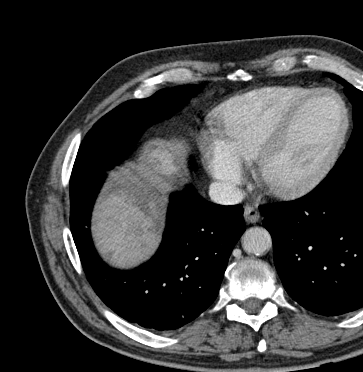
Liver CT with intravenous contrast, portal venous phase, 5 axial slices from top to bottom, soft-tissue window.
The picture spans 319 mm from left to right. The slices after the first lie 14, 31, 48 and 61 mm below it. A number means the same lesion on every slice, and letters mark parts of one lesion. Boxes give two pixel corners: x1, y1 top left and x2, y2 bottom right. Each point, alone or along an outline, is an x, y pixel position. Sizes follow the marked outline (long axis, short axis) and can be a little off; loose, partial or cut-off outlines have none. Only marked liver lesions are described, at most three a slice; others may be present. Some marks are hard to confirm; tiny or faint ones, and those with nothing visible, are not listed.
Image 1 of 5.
(1) There is a poorly enhancing, hypoattenuating mass lesion in the right liver lobe. This slice passes near its upper end. It measures about 35 HU against about 80 HU in the liver around it. Position: (145, 186).
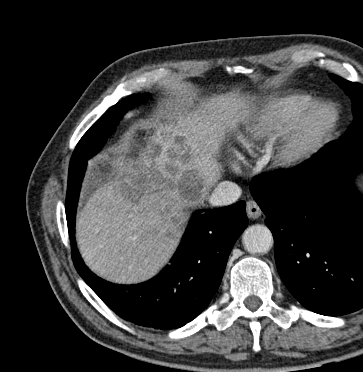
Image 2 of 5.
This slice shows at least two marked liver lesions. (1) Large lobulated hypoattenuating lesion, mostly in the right hepatic lobe, at (133, 175). (2) 6 mm hypoattenuating focal lesion in the right lobe, within x1=166 y1=232 x2=171 y2=236. At this size, lesion 2 is too small to characterize. Lesion 1 is hypoattenuating to the liver parenchyma by about 40 HU (45 versus 85 HU). It is partially enhancing, ranging from about 0 to 80 HU.
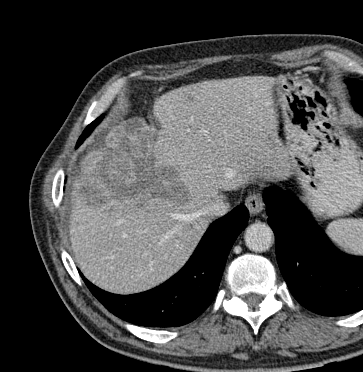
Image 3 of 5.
Two focal liver lesions are marked on this slice. (1) Large poorly enhancing, hypoattenuating lesion mostly in the right hepatic lobe, at (129, 172). (3) Hypoattenuating focal lesion, in the left hepatic lobe, at (189, 97). This slice passes near its upper end. Lesion 1 measures about 55 HU against about 90 HU in the liver around it. It could be a cluster of lesions or two adjacent lesions that have merged.
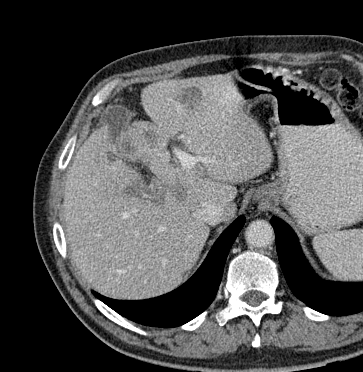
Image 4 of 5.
This slice shows six marked areas, which belong to two liver lesions. (1a) Lobulated poorly enhancing, hypoattenuating part in the right hepatic lobe, at (126, 149). This slice passes near its lower end. (3) 23 x 19 mm round hypoattenuating, poorly enhancing lesion mostly in the left hepatic lobe, within x1=176 y1=86 x2=201 y2=108. (1b) Poorly enhancing, hypoattenuating part in the liver, at (179, 191). It is larger on the slices above. Part 1a measures about 55 HU against about 90 HU in the liver around it. Its outline is notched, as when neighboring lesions touch.
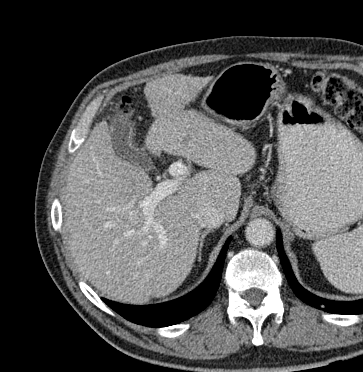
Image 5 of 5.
(4) A hypoattenuating lesion is seen in the liver; it measures about 5 mm on this slice. It is too small to characterize. Its bounding box is x1=184 y1=138 x2=188 y2=141.
IMPRESSION: Marked liver lesions in both lobes; areas that are separate on one slice join above or below it.